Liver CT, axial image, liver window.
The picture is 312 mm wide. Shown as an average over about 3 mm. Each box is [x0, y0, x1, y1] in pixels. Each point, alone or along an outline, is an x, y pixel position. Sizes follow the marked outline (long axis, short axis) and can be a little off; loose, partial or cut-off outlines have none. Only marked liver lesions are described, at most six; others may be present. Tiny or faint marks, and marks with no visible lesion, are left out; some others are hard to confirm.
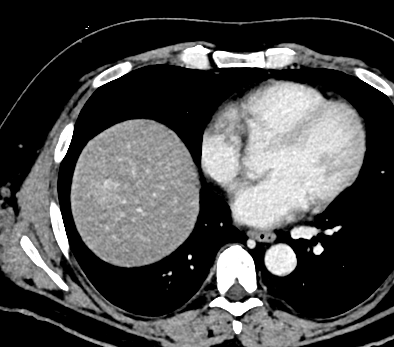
On this image: A faintly hyperattenuating focal lesion is seen in the right liver lobe. Its attenuation is about 85 HU; the adjacent liver is about 70 HU. Location on the image: (107, 194).
Summary: Faintly hyperattenuating focal lesion in the right liver lobe.